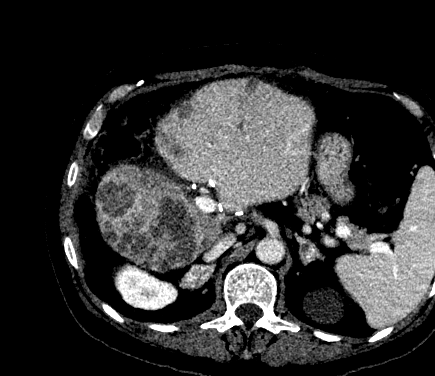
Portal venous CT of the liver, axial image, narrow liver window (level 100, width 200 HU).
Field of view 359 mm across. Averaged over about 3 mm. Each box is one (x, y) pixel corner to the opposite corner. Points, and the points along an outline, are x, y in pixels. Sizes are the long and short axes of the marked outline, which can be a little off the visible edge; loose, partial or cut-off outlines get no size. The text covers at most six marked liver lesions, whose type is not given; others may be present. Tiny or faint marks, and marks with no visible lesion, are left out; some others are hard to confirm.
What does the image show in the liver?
This slice shows five marked areas, which belong to four liver lesions. (1a) Large lobulated hypoattenuating part, mostly in the right hepatic lobe, abutting the liver capsule, at (171, 239). It is larger on the slices above. (1b) Rounded hypoattenuating part in the right liver lobe, at (113, 199). This slice passes near its lower end. (2) 1.2 x 1.0 cm round hypoattenuating lesion in the left hepatic lobe, within (246, 79) to (258, 92). (3) Ovoid hypoattenuating focal lesion, 1.3 x 1.0 cm, in the liver, within (178, 104) to (191, 117). (4) 1.1 x 1.0 cm hypoattenuating lesion in the liver, within (170, 145) to (183, 156).
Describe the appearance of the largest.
Part 1a measures about 65 HU against about 100 HU in the liver around it. It enhances unevenly, from about 40 to 105 HU. It could be a cluster of lesions or two adjacent lesions that have merged.